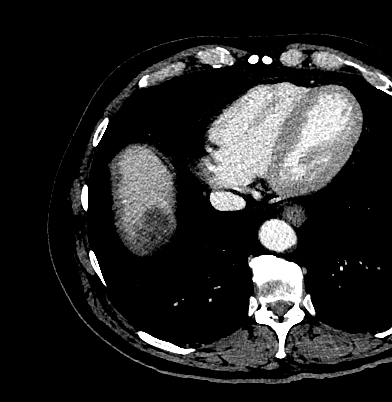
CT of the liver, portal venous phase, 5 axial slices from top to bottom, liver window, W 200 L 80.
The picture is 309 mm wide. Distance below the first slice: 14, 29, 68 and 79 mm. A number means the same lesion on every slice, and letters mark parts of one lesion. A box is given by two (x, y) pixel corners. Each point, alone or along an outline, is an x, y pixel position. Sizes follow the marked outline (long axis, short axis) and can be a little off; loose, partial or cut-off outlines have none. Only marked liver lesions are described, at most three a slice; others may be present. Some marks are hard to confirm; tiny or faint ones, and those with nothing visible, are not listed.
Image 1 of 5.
(1) A hypoattenuating, poorly enhancing lesion is seen in the right liver lobe; it measures about 4.0 x 3.1 cm on this slice. Its attenuation is about 35 HU; the adjacent liver is about 100 HU. Position: (132, 206)-(174, 254).
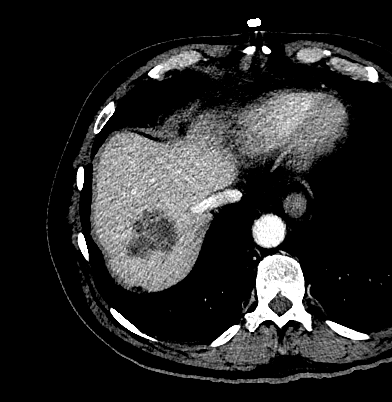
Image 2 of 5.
(1) Hypoattenuating, poorly enhancing mass in the right hepatic lobe, about 4.5 x 3.7 cm. It measures about 50 HU against about 105 HU in the liver around it. It is well defined. Location on the image: (127, 209)-(177, 257).
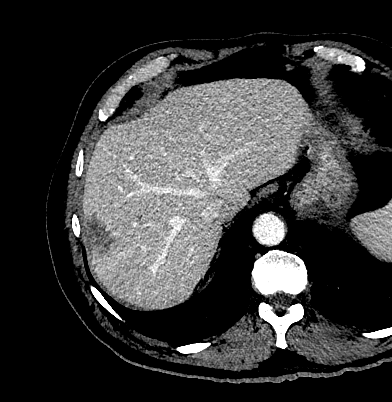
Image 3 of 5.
(2) An oval hypoattenuating, poorly enhancing mass is seen in the right hepatic lobe. It is larger on the slices below. It measures about 60 HU against about 105 HU in the liver around it. Position: (98, 238).
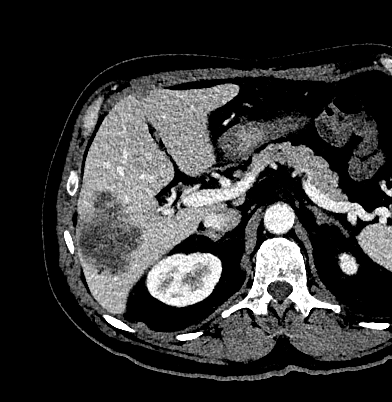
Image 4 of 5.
(2) This slice shows a poorly enhancing, hypoattenuating lesion in the right lobe, about 6.7 x 5.2 cm. It is hypoattenuating to the liver parenchyma by about 65 HU (50 versus 115 HU). Its bounding box is (77, 191)-(141, 274).
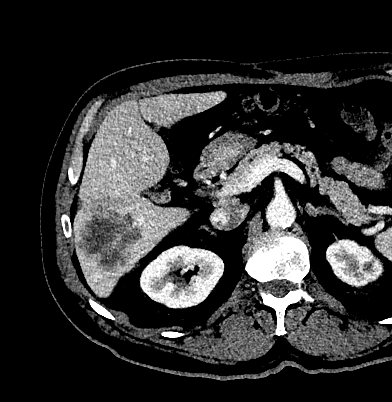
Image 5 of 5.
(2) Hypoattenuating mass lesion in the right hepatic lobe, about 5.8 x 4.9 cm. It measures about 55 HU against about 115 HU in the liver around it. It is partially enhancing, ranging from about 25 to 95 HU. Its bounding box is (79, 198)-(140, 270).
IMPRESSION: Two marked liver lesions are seen on these slices in the right lobe. The largest spans 53 mm transverse, 68 mm anteroposterior and 66 mm craniocaudal, volume about 90 mL.